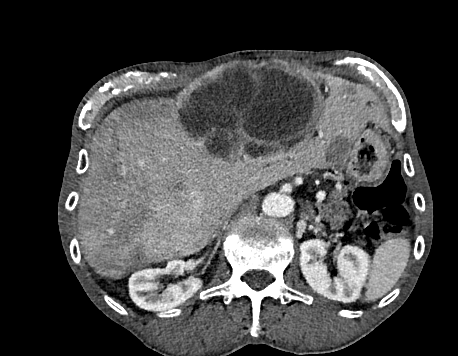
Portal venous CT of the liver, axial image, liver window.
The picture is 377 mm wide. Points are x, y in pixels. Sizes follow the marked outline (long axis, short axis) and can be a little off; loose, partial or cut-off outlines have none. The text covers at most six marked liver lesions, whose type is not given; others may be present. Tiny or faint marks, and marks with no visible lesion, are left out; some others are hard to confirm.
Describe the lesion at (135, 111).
Faintly hypoattenuating lesion in the right hepatic lobe. Its attenuation is about 70 HU; the adjacent liver is about 80 HU.
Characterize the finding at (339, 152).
Rounded hypoattenuating lesion in the left lobe, about 26 x 23 mm. It measures about 65 HU against about 90 HU in the liver around it.
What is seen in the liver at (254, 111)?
Hypoattenuating mass mainly in the left lobe, about 118 x 75 mm. It is hypoattenuating to the liver parenchyma by about 60 HU (30 versus 90 HU).